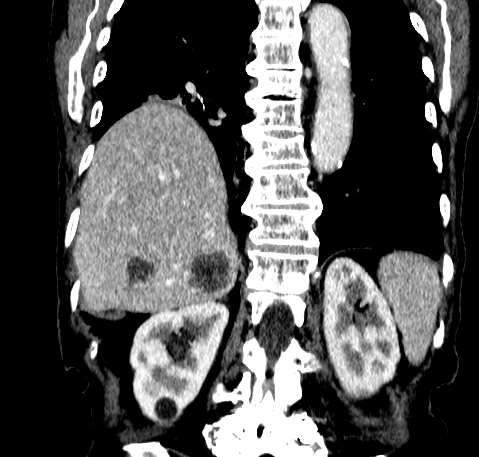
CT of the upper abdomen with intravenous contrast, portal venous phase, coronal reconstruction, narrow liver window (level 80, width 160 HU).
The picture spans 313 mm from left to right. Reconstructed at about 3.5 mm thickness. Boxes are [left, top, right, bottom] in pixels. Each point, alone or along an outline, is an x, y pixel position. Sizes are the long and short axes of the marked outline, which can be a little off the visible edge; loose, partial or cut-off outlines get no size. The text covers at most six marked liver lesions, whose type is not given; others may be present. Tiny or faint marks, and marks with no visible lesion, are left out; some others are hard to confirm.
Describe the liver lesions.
Two marked liver lesions are seen on this plane. (1) Round hypoattenuating, poorly enhancing lesion, 30 x 28 mm, mostly in the right hepatic lobe, within [189, 252, 230, 294]. (2) Hypoattenuating lesion, 20 x 18 mm, in the right liver lobe, within [127, 257, 154, 285].
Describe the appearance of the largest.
Lesion 1 is hypoattenuating to the liver parenchyma by about 60 HU (40 versus 100 HU).